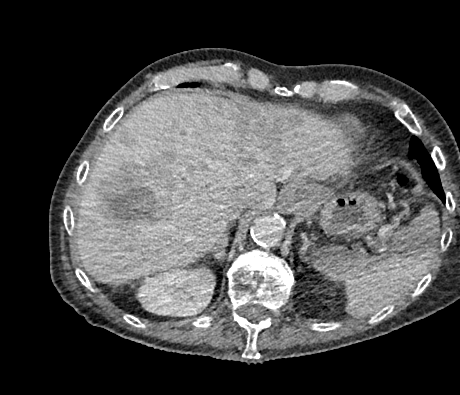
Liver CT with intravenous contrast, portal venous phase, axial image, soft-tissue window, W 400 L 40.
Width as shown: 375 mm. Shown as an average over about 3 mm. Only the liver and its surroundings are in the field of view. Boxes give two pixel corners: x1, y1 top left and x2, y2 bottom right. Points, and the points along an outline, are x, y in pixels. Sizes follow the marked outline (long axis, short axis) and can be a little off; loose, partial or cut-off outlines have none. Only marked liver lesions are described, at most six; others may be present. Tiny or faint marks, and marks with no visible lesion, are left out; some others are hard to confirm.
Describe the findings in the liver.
There are four marked areas on this slice; they are parts of two liver lesions. (1) Large lobulated hypoattenuating mass in the left hepatic lobe, at (257, 132). (2a) Hypoattenuating part, in the right lobe, at (125, 199). It is larger on the slices below. (2b) Lobulated hypoattenuating part mainly in the right lobe, at (167, 157). It is larger on the slices below. (2c) Hypoattenuating part, in the right liver lobe, anteriorly, at (125, 137). It is larger on the slices below.
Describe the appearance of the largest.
Lesion 1's attenuation is about 85 HU; the adjacent liver is about 105 HU. It may consist of adjoining lesions.